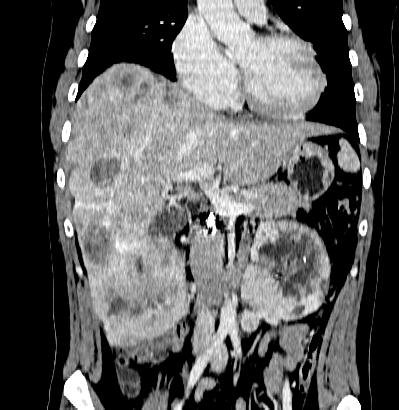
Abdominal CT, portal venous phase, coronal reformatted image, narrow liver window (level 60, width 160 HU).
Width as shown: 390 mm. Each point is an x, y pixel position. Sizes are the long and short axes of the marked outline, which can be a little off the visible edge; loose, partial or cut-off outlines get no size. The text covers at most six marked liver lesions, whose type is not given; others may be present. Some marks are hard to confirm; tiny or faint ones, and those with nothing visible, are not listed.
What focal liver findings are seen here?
There are four marked areas on this plane; they are parts of three liver lesions. (1) Large lesion with heterogeneous enhancement, mostly in the right hepatic lobe, at (112, 121). (2a) Large mildly hypoattenuating part, in the right liver lobe, at (121, 299). (3) Hypoattenuating, poorly enhancing mass lesion, 45 by 31 mm, in the right liver lobe, at (98, 247). (2b) Mildly hypoattenuating part in the liver, at (162, 255).
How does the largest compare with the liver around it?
Lesion 1 could be a cluster of lesions or two adjacent lesions that have merged.